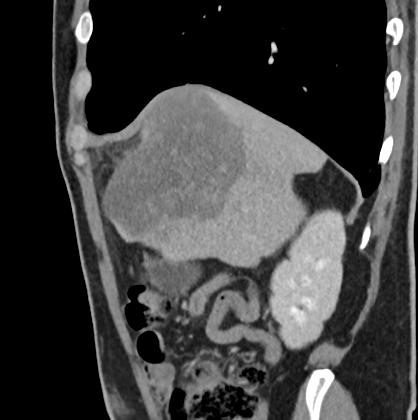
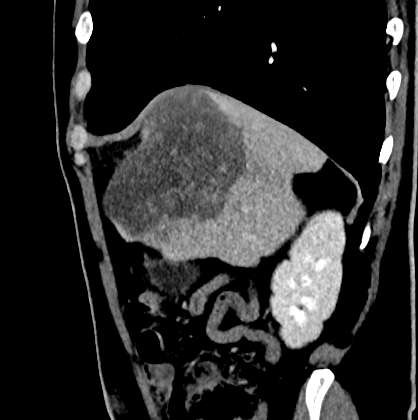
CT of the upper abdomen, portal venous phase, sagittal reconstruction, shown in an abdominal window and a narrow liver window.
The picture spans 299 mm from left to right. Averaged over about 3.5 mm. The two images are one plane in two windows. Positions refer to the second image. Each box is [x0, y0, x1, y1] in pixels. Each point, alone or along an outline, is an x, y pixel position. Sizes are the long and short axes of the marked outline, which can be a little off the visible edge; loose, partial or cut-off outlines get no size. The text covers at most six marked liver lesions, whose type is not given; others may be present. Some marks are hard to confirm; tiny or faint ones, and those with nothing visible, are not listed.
On this image: A large hypoattenuating, poorly enhancing lesion is seen in the right lobe, subcapsular. Its attenuation is about 45 HU; the adjacent liver is about 95 HU. Location on the image: (191, 155).
Summary: Large hypoattenuating, poorly enhancing lesion in the right lobe on this plane.